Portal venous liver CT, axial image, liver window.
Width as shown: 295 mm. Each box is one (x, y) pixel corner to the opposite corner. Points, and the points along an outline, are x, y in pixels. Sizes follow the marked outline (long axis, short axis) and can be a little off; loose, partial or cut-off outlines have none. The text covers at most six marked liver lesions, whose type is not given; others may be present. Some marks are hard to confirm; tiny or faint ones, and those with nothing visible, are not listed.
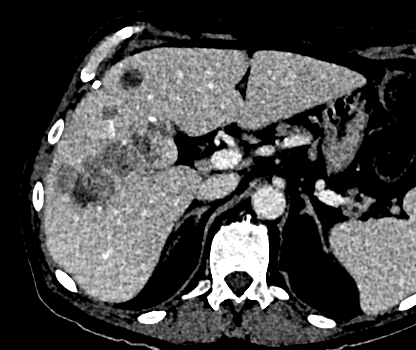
Three marked liver lesions are seen on this slice. (1) Lobulated hypoattenuating mass lesion mostly in the right hepatic lobe, 91 by 39 mm overall, outline 151,121 163,122 170,130 169,136 163,142 160,158 148,172 129,176 120,186 112,205 79,207 72,202 67,193 56,189 55,174 59,165 77,165 86,157 95,154 107,139 124,140 133,130. (2) 18 by 15 mm rounded hypoattenuating lesion in the liver, within (120, 68) to (143, 89). (3) Hypoattenuating focal lesion, in the right liver lobe, anteriorly, at (108, 113). This slice passes near its lower end. Lesion 1 measures about 75 HU against about 105 HU in the liver around it. It shows heterogeneous contrast enhancement, from about 45 to 105 HU. Its outline is notched, as when neighboring lesions touch.